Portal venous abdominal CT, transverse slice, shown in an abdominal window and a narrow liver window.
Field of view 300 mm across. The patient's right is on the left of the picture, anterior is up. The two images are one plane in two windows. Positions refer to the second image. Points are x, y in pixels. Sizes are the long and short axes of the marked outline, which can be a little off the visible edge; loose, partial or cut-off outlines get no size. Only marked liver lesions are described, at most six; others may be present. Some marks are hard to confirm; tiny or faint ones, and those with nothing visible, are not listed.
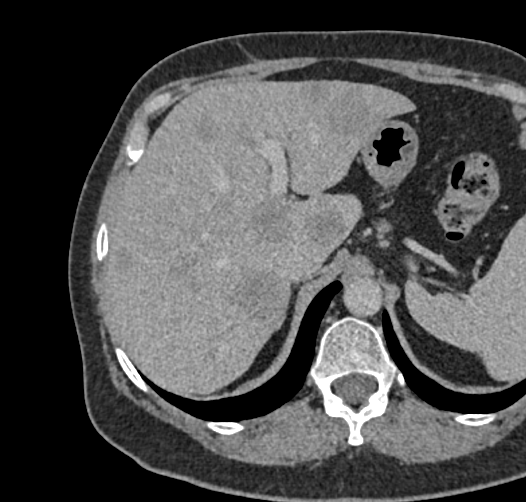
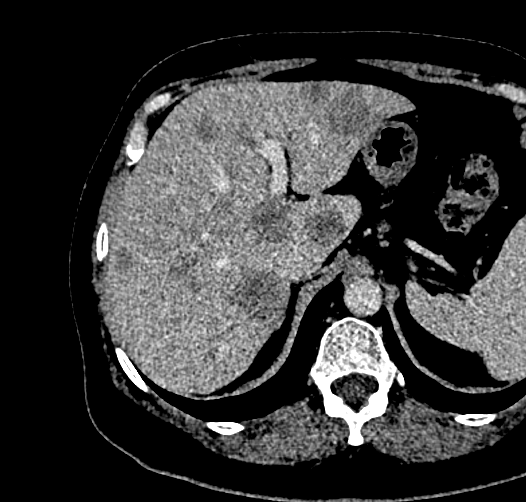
Description: This slice shows at least eight marked areas, which belong to at least seven liver lesions. (1) 44 x 30 mm slightly hypoattenuating mass lesion in the left liver lobe, subcapsular, at (346, 112). (2) 34 x 30 mm rounded hypoattenuating mass in the right liver lobe, at (259, 295). (3) 27 x 26 mm hypoattenuating focal lesion in the liver, at (271, 220). (4) 25 x 22 mm rounded hypoattenuating lesion in the liver, subcapsular, at (326, 228). (5a) Rounded hypoattenuating part, in the liver, at (206, 132). This slice passes near its lower end. (6) 12 x 11 mm rounded hypoattenuating lesion in the right lobe, at (123, 259). Lesion 1's attenuation is about 60 HU; the adjacent liver is about 75 HU.
Impression: Multiple liver lesions in both lobes, up to 4.4 cm here. All are hypoattenuating to the liver.